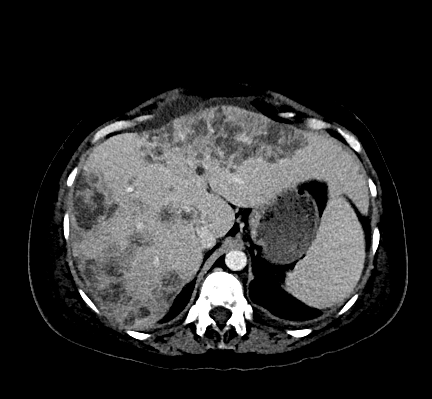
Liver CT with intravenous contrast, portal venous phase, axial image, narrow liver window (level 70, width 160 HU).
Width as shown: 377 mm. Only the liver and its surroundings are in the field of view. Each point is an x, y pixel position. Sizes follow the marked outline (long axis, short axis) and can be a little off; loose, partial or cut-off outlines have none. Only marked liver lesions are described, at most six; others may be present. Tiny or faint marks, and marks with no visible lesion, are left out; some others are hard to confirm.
This slice shows at least six marked areas, which belong to at least two liver lesions. (1a) Large hypoattenuating, poorly enhancing part mostly in the left hepatic lobe, at (229, 142). (1b) Hypoattenuating part in the right hepatic lobe, 8.3 x 4.1 cm overall, at (103, 278). (1c) Hypoattenuating, poorly enhancing part, 5.1 x 4.2 cm, in the right liver lobe, at (90, 204). (2) Ovoid hypoattenuating lesion, 3.4 x 2.1 cm, mostly in the right hepatic lobe, subcapsular, at (171, 283). (1d) Lobulated hypoattenuating, poorly enhancing part, 3.5 x 1.5 cm overall, in the liver, at (167, 215). (1e) 1.1 x 0.9 cm hypoattenuating part in the left liver lobe, at (200, 170). Part 1a is hypoattenuating to the liver parenchyma by about 35 HU (55 versus 90 HU). It could be a cluster of lesions or two adjacent lesions that have merged.